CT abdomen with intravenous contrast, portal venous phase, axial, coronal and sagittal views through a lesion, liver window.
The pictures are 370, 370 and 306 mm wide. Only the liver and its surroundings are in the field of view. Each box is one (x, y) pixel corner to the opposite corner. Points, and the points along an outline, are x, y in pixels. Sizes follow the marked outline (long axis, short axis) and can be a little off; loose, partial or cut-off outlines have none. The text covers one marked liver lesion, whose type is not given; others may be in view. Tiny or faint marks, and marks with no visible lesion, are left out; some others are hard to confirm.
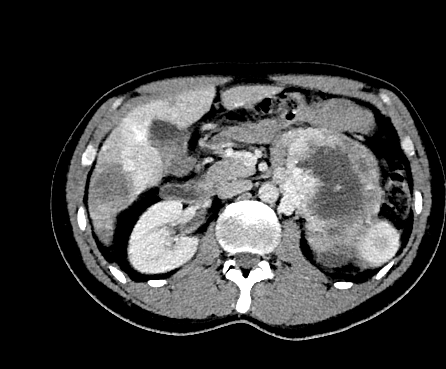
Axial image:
There is a poorly enhancing, hypoattenuating lesion in the right liver lobe, subcapsular, measuring about 4.1 x 3.5 cm. Its attenuation is about 50 HU; the adjacent liver is about 85 HU. Outline: 104,162 112,162 119,164 131,182 131,190 128,197 121,204 117,206 109,205 95,206 90,201 90,186 92,177 98,166.
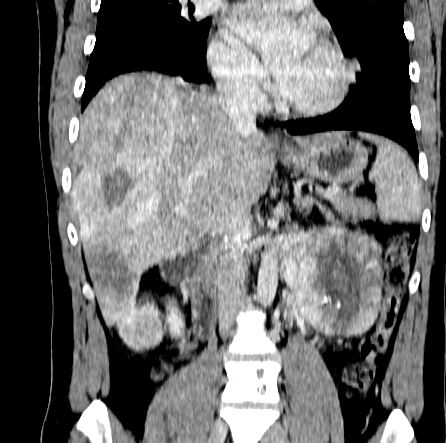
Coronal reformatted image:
5.7 x 3.3 cm. Its outline runs through 94,243 108,243 109,246 116,248 116,250 123,255 125,262 132,272 132,293 129,298 118,307 106,307 104,305 107,300 106,296 98,291 91,276 86,253 88,248 93,246.
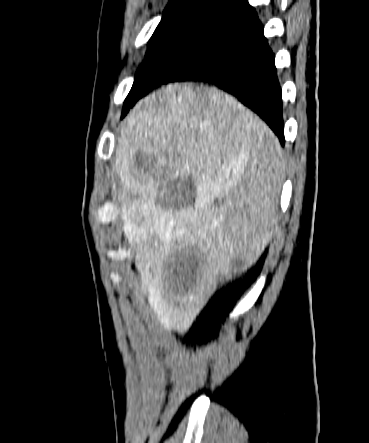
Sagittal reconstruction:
Position: (184, 269).
Summary: Poorly enhancing, hypoattenuating lesion in the right liver lobe.